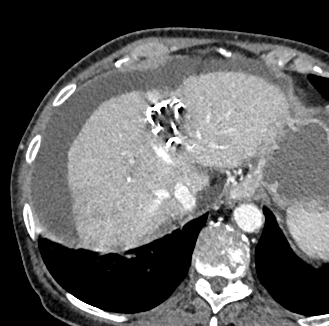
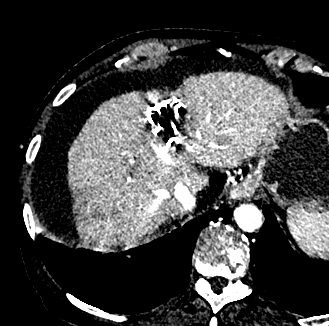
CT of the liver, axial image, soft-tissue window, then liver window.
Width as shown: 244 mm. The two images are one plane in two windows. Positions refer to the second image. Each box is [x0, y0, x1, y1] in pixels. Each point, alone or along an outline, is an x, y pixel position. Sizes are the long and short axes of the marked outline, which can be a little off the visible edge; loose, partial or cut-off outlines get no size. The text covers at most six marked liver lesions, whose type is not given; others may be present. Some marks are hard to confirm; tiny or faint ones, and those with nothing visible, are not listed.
Description: One marked liver lesion appears as at least two separate parts on this slice. (1a) Hypoattenuating part, in the right lobe, at (95, 214). It is larger on the slices below. (1b) Hypoattenuating part in the right hepatic lobe, at (77, 212). It is larger on the slices below.